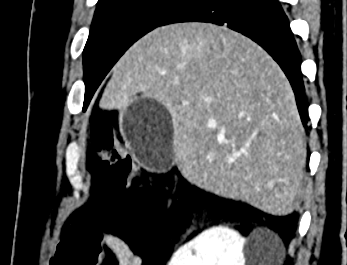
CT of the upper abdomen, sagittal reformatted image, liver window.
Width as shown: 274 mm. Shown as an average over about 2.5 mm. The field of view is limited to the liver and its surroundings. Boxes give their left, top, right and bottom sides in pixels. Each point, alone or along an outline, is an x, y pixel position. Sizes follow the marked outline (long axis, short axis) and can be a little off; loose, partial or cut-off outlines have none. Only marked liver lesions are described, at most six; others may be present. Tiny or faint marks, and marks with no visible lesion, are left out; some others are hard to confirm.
A slightly hyperattenuating focal lesion is seen in the right hepatic lobe. It is hyperattenuating to the liver parenchyma by about 15 HU (85 versus 70 HU). It lies at (189, 52).